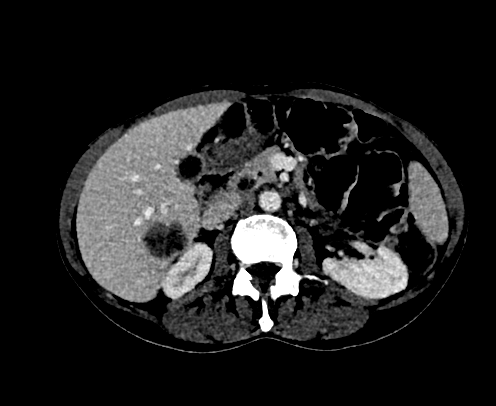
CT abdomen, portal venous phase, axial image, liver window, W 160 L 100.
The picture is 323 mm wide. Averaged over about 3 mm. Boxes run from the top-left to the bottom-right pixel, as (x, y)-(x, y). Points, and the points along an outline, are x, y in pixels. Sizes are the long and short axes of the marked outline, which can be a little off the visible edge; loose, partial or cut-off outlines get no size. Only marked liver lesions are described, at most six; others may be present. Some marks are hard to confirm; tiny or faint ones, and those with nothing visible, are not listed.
Findings: This slice shows a hypoattenuating, poorly enhancing lesion in the right liver lobe, about 29 by 23 mm. It is hypoattenuating to the liver parenchyma by about 70 HU (40 versus 110 HU). Location on the image: (143, 222)-(186, 257).
Impression: Hypoattenuating, poorly enhancing lesion, 2.9 cm, in the right liver lobe.